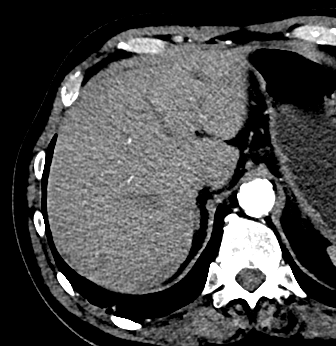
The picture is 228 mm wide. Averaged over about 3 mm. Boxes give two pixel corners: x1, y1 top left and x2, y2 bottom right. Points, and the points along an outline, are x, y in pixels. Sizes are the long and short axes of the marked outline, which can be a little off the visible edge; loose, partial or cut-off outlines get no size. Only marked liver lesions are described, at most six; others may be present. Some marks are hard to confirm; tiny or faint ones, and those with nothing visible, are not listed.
CT of the upper abdomen, transverse slice, narrow liver window (level 60, width 180 HU).
On this image: This slice shows a hypoattenuating lesion in the liver, about 8 mm. At this size it is too small to characterize. Position: x1=192 y1=70 x2=202 y2=79.
Summary: Hypoattenuating lesion in the liver, up to 8 mm here.